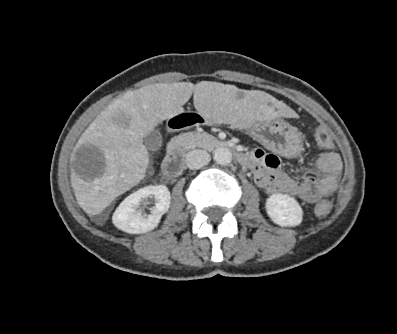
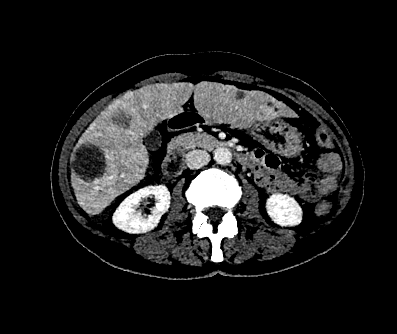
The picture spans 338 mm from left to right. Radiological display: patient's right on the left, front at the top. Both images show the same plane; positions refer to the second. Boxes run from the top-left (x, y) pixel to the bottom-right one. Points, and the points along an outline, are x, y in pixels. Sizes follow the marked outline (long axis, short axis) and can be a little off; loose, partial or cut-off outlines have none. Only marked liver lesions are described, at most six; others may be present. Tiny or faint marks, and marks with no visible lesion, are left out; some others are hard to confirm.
CT abdomen, portal venous phase, axial image, shown in an abdominal window and a narrow liver window.
Three focal liver lesions are marked on this slice. (1) 32 by 30 mm round hypoattenuating lesion in the right liver lobe, outline 82,144 91,144 96,146 103,153 105,158 106,164 105,172 101,176 92,180 84,180 79,177 74,172 71,165 76,149. (2) Hypoattenuating lesion in the right hepatic lobe, anteriorly, at (121, 118). This slice passes near its lower end. (3) Hypoattenuating focal lesion, in the left lobe, at (239, 95). It is larger on the slices above. Lesion 1's attenuation is about 30 HU; the adjacent liver is about 105 HU. Its margin is well defined.